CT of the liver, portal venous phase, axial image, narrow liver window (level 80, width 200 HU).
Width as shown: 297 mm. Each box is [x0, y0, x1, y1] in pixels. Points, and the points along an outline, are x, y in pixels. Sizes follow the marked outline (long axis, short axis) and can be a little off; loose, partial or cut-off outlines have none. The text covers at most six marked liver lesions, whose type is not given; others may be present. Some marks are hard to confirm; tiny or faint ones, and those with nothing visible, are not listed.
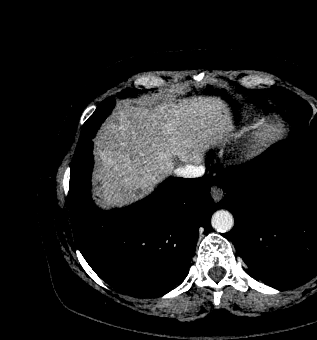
On this image: This slice shows at least two marked liver lesions. (1) Ovoid hypoattenuating, poorly enhancing lesion, 13 x 9 mm, in the liver, outline 174,157 180,159 183,165 182,166 173,165 171,160. (2) 6 mm hypoattenuating lesion in the right liver lobe, outline 136,190 140,190 140,193 138,195 136,195. At this size, lesion 2 is too small to characterize. Lesion 1 is hypoattenuating to the liver parenchyma by about 45 HU (55 versus 100 HU).
Impression: Multiple liver lesions, up to 1.3 cm here.